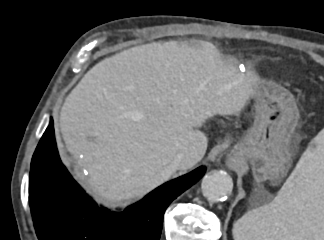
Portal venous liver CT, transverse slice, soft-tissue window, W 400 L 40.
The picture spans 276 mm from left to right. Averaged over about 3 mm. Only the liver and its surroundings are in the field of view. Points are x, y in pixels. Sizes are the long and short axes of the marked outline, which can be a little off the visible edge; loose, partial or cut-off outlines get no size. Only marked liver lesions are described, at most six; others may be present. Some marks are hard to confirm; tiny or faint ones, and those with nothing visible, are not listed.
Description: This slice shows a hypoattenuating lesion in the liver. It lies at (89, 138).
Summary: Hypoattenuating lesion in the liver on this slice.